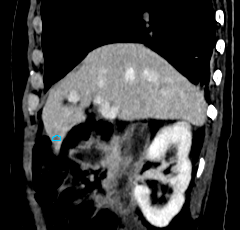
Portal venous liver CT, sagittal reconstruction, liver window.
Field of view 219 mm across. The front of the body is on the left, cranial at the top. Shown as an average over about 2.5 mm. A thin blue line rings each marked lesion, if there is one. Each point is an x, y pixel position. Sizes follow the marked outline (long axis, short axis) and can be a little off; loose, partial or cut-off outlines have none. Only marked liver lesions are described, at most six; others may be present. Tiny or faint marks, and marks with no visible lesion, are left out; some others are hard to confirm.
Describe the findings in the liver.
There is a hypoattenuating lesion in the liver, measuring about 0.6 x 0.4 cm. It is too small to characterize.